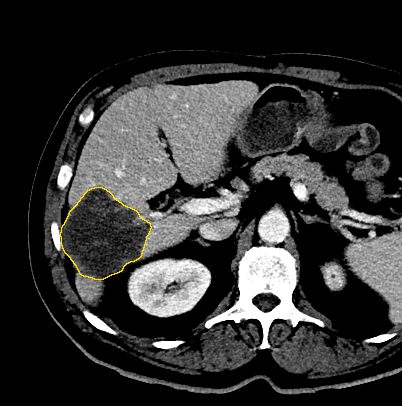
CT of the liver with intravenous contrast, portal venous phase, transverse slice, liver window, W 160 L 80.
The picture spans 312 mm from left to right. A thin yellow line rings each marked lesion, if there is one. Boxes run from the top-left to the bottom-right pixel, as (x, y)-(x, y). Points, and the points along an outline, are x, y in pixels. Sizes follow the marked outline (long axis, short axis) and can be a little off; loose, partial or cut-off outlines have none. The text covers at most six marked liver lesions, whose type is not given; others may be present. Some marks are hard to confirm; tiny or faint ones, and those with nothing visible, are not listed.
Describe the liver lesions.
Rounded hypoattenuating mass in the right hepatic lobe, about 71 by 69 mm.
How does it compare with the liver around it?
Its attenuation is about 25 HU; the adjacent liver is about 90 HU.